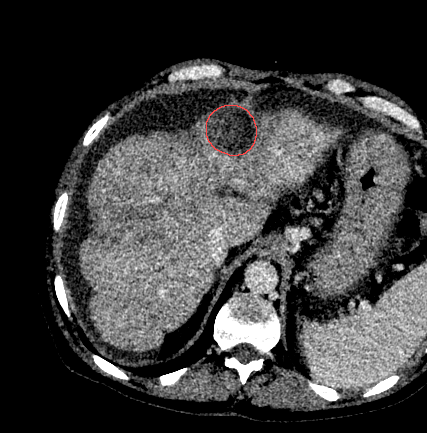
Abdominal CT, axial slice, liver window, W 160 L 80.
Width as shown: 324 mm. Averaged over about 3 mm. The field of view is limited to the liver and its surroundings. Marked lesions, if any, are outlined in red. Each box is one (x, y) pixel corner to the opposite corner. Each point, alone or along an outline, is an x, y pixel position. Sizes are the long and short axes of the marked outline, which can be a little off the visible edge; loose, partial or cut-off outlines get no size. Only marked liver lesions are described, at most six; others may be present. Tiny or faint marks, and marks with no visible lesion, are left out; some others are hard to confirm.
This slice shows a round hypoattenuating mass in the left hepatic lobe, about 39 x 37 mm. It is hypoattenuating to the liver parenchyma by about 40 HU (35 versus 75 HU).